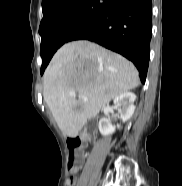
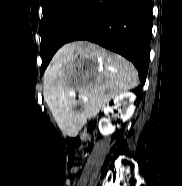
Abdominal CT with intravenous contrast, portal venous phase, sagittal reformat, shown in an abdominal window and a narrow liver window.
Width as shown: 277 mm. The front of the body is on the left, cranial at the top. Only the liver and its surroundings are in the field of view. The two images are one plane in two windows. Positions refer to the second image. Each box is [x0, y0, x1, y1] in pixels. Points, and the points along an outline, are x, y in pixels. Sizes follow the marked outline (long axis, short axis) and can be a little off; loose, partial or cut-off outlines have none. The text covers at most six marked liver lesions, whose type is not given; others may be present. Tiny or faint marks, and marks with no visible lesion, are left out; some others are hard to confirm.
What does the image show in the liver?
This plane shows three marked liver lesions. (1) Hypoattenuating lesion, 68 x 56 mm, in the liver, within [61, 50, 98, 90]. (2) 16 x 13 mm hypoattenuating lesion in the right hepatic lobe, within [73, 104, 83, 112]. (3) Hypoattenuating focal lesion, 10 x 9 mm, in the right liver lobe, within [105, 88, 110, 94].
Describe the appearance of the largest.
Lesion 1 measures about 90 HU against about 110 HU in the liver around it.